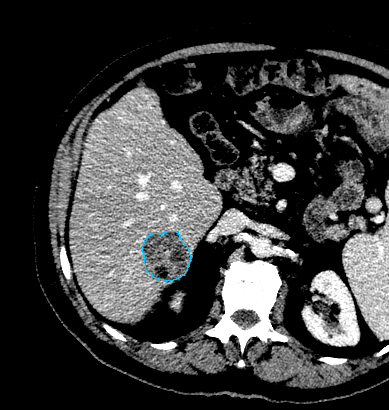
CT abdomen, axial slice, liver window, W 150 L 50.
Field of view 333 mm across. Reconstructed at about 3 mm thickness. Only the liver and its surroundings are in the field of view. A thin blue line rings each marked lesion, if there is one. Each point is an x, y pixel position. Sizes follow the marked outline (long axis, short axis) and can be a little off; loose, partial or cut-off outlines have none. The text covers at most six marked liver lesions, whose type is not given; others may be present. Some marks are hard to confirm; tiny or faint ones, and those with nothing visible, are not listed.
Findings: A round hypoattenuating lesion is seen in the right liver lobe; it measures about 44 by 40 mm on this slice. Its attenuation is about 35 HU; the adjacent liver is about 70 HU. It is heterogeneous, ranging from about -5 to 60 HU.
Summary: Round hypoattenuating lesion in the right liver lobe, up to 4.4 cm here.